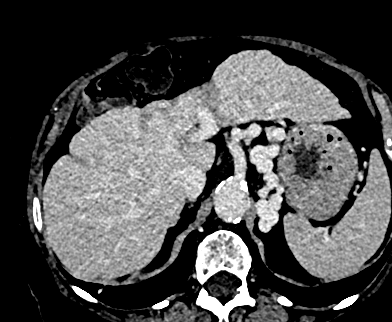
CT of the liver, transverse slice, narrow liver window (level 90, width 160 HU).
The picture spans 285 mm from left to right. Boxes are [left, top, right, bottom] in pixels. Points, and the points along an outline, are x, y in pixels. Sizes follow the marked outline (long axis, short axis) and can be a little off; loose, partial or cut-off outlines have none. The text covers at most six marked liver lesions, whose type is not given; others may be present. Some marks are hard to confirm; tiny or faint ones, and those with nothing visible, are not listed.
Description: An ovoid hypoattenuating lesion is seen in the left liver lobe; it measures about 18 by 13 mm on this slice. It measures about 95 HU against about 120 HU in the liver around it. Its edge follows 208,83 212,83 217,90 218,100 213,106 204,104 200,98 199,89.
IMPRESSION: Ovoid hypoattenuating lesion, 1.8 cm, in the left liver lobe.